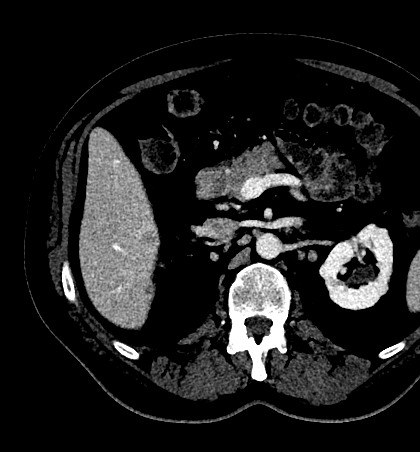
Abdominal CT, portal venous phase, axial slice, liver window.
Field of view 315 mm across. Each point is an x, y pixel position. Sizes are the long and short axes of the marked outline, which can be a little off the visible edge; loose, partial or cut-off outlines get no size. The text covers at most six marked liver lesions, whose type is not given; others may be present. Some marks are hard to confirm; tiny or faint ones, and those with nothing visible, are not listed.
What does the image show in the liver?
There is a hypoattenuating lesion in the right lobe.
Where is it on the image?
It lies at (149, 238).